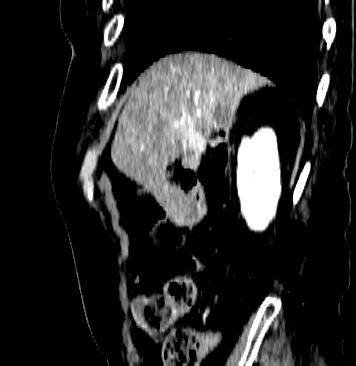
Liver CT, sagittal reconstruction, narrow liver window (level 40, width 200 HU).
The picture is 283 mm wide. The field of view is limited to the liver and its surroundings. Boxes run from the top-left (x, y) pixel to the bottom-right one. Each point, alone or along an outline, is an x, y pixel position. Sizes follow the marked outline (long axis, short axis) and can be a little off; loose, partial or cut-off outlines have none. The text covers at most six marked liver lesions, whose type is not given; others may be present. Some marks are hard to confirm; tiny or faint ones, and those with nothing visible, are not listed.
Description: There is an oval hypoattenuating focal lesion in the liver, measuring about 16 x 9 mm. It is hypoattenuating to the liver parenchyma by about 30 HU (45 versus 75 HU). Its outline runs through 218,106 224,106 224,108 226,109 226,124 218,124 216,116.
Summary: Oval hypoattenuating focal lesion in the liver, up to 1.6 cm here.